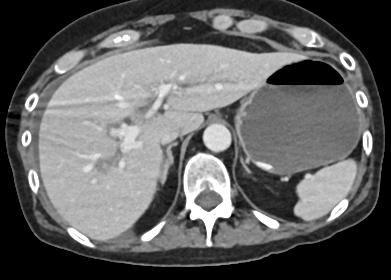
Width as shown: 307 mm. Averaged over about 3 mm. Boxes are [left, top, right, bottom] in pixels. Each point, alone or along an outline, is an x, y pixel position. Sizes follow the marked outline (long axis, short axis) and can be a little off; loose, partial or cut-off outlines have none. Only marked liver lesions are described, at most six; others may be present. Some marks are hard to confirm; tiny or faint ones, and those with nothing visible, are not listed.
Portal venous liver CT, axial image, soft-tissue window.
On this image: A rounded hypoattenuating lesion is seen in the right lobe; it measures about 14 x 12 mm on this slice. It measures about 70 HU against about 120 HU in the liver around it. Its bounding box is [95, 158, 112, 173].
Summary: Rounded hypoattenuating lesion in the right lobe, 1.4 cm on this slice.